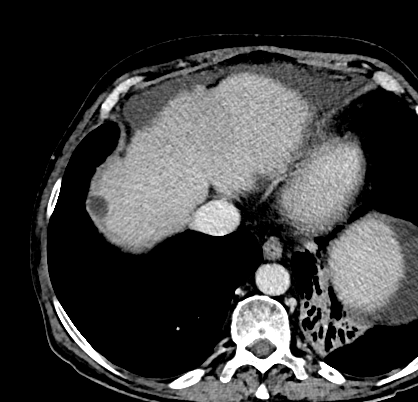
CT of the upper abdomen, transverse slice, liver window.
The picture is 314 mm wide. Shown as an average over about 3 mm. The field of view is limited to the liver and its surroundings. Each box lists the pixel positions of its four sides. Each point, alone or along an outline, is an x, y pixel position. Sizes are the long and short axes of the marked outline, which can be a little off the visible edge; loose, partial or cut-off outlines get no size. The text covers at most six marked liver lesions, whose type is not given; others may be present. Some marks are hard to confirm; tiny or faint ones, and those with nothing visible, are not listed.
Findings: There is a hypoattenuating lesion in the right lobe. This slice passes near its upper end. It measures about 0 HU against about 65 HU in the liver around it. Position: (98, 205).
Impression: Hypoattenuating lesion in the right lobe.